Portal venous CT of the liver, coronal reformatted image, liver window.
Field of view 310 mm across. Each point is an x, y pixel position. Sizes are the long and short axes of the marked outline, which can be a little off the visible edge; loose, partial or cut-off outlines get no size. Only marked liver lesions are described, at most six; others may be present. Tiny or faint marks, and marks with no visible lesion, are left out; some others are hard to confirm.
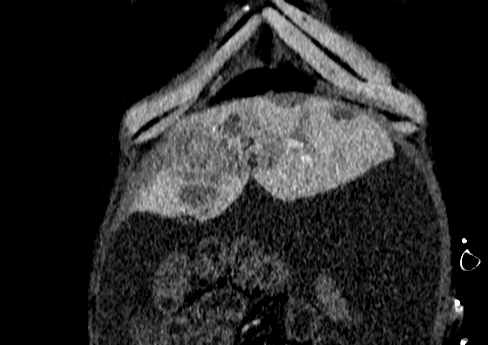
{"findings": "This plane shows three marked liver lesions. (1) Large lobulated hypoattenuating mass mainly in the left lobe, at (201, 155). (2) 23 x 10 mm poorly enhancing, hypoattenuating focal lesion in the left hepatic lobe, at (288, 98). (3) Ovoid hypoattenuating, poorly enhancing lesion, 12 x 7 mm, in the left lobe, at (343, 112).", "appearance": "Lesion 1 is hypoattenuating to the liver parenchyma by about 25 HU (75 versus 100 HU). It could be a cluster of lesions or two adjacent lesions that have merged.", "impression": "Three liver lesions in the left lobe on this plane. All are hypoattenuating to the liver."}